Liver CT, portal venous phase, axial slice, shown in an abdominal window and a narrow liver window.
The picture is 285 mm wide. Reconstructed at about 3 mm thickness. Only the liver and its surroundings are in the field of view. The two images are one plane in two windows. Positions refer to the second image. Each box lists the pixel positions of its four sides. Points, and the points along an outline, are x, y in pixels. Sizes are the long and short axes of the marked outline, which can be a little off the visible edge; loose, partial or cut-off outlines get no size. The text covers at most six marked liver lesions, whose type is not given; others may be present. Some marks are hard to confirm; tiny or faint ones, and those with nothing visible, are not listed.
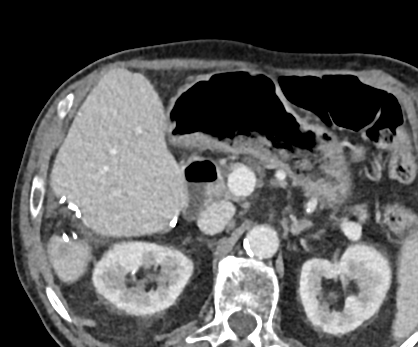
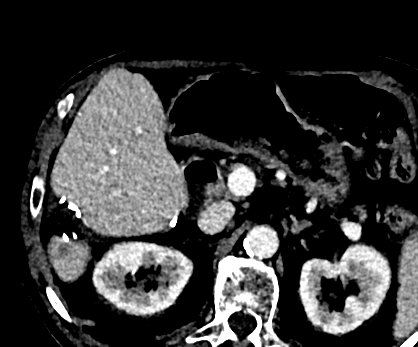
This slice shows a hypoattenuating lesion in the right lobe, posteriorly, about 1.0 x 0.8 cm. Its attenuation is about 75 HU; the adjacent liver is about 115 HU. Its edge follows (62, 243) (68, 245) (68, 252) (65, 255) (60, 256) (57, 250) (58, 246).